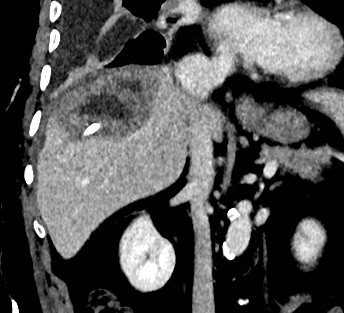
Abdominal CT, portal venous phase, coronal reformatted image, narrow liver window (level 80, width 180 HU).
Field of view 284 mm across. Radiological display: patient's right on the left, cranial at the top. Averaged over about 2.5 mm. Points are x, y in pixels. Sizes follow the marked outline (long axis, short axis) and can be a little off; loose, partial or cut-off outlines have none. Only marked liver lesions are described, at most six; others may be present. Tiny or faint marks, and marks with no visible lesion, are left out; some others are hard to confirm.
Description: There is a hypoattenuating lesion in the right lobe, subcapsular, measuring about 94 by 61 mm. Its attenuation is about 60 HU; the adjacent liver is about 100 HU. It is heterogeneous, ranging from about 25 to 90 HU. It contains markedly hyperattenuating material (over 1000 HU).
Summary: Hypoattenuating lesion in the right lobe, 9.4 cm on this plane.